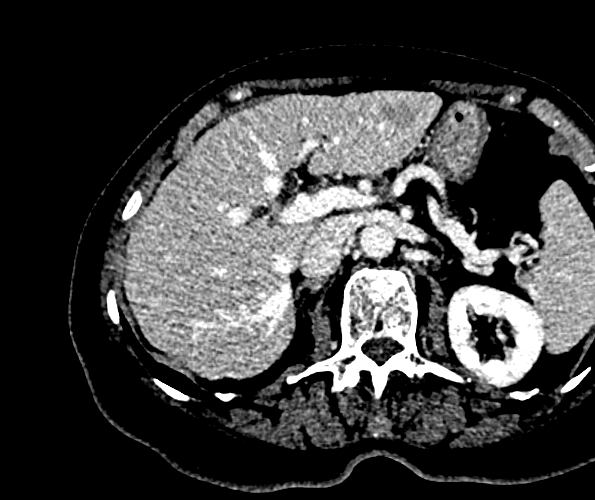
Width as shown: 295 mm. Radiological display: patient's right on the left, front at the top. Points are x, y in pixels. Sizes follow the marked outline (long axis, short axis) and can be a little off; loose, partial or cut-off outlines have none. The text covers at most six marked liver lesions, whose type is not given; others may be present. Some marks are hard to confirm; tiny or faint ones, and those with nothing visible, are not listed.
Portal venous CT of the liver, axial image, liver window, W 200 L 100.
{"findings": "A hypoattenuating lesion is seen in the left hepatic lobe; it measures about 17 x 12 mm on this slice.", "appearance": "It measures about 105 HU against about 135 HU in the liver around it.", "position": "(400, 114).", "impression": "Hypoattenuating lesion in the left hepatic lobe, 1.7 cm on this slice."}